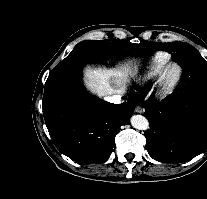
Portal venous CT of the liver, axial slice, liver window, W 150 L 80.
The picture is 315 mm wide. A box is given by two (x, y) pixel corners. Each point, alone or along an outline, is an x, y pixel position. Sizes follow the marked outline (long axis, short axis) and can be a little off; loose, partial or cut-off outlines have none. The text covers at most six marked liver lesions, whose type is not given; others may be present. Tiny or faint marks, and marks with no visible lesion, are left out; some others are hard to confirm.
Findings: Round hypoattenuating lesion mostly in the left hepatic lobe, about 25 by 21 mm. It is hypoattenuating to the liver parenchyma by about 25 HU (95 versus 120 HU). Its outline runs through (111, 76) (116, 76) (117, 77) (119, 77) (123, 81) (123, 85) (118, 89) (114, 89) (112, 88) (109, 85) (109, 82) (108, 81) (109, 78).
Conclusion: Round hypoattenuating lesion, 2.5 cm, mostly in the left hepatic lobe.